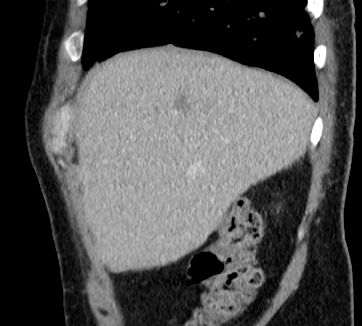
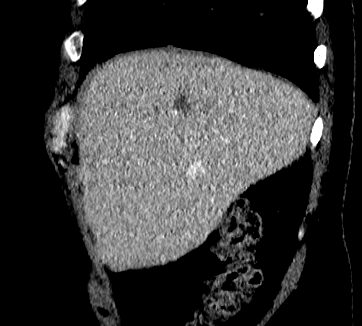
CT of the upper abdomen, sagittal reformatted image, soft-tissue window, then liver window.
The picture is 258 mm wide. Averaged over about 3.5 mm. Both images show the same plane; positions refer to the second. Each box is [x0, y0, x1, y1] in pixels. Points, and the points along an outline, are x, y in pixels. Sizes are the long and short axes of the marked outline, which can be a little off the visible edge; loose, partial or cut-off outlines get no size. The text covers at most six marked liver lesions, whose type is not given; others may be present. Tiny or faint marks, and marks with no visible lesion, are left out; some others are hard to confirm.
There is a hypoattenuating lesion in the right liver lobe, measuring about 15 x 12 mm. Its attenuation is about 60 HU; the adjacent liver is about 100 HU. Position: [175, 94, 192, 114].